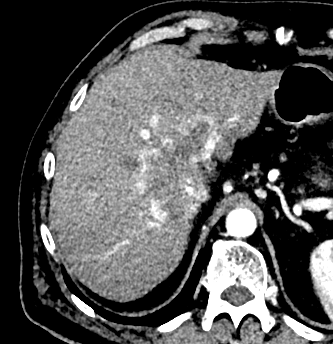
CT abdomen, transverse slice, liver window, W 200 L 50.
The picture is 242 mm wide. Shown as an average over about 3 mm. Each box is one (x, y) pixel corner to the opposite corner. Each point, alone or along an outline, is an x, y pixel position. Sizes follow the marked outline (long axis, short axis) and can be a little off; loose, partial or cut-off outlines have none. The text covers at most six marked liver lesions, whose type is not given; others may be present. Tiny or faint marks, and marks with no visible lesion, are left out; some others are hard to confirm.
- Findings: There are three marked areas on this slice; they are parts of two liver lesions. (1a) Large hypoattenuating part in the liver, at (174, 163). (1b) Faintly hypoattenuating part in the left liver lobe, subcapsular, at (226, 136). (2) Ovoid hypoattenuating lesion, 11 by 8 mm, in the right lobe, within (123, 158) to (137, 169).
- Appearance: Part 1a measures about 55 HU against about 80 HU in the liver around it. It may consist of adjoining lesions.
- Impression: Multiple liver lesions in both lobes. All are hypoattenuating to the liver.